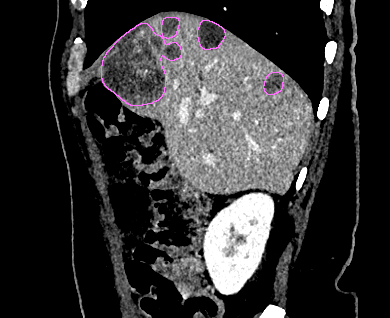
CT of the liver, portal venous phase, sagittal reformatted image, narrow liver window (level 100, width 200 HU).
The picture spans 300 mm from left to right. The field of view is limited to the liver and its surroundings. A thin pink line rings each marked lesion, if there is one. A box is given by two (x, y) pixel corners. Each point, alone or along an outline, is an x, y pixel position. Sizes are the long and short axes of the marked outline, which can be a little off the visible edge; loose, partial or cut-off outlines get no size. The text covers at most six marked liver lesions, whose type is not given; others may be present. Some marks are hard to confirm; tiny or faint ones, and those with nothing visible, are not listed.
On this image: This plane shows four marked areas, which belong to three liver lesions. (1a) Hypoattenuating part, 6.4 x 5.6 cm, in the right hepatic lobe, subcapsular, at (132, 69). (2) 2.2 x 2.1 cm hypoattenuating lesion in the right lobe, abutting the liver capsule, at (210, 35). (3) Oval hypoattenuating lesion, 1.8 x 1.4 cm, in the right lobe, toward the back, at (273, 84). (1b) Oval hypoattenuating part, 1.7 x 1.3 cm, in the right liver lobe, at (170, 25). Part 1a is hypoattenuating to the liver parenchyma by about 50 HU (60 versus 110 HU). It enhances only in part, measuring from about 35 to 100 HU.
Conclusion: Multiple liver lesions in the right lobe, up to 6.4 cm here. All are hypoattenuating to the liver.